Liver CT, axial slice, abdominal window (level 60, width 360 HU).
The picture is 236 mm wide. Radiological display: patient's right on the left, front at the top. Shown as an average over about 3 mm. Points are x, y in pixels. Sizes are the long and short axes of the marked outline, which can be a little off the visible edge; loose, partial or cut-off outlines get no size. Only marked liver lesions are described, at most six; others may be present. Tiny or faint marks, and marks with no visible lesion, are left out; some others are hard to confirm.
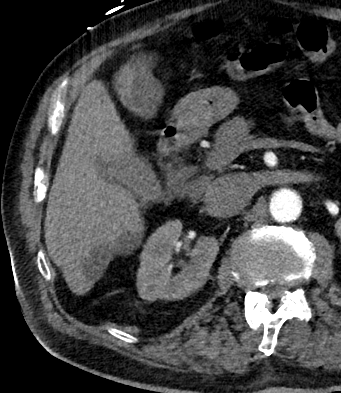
On this image: This slice shows three marked areas, which belong to two liver lesions. (1) Hypoattenuating focal lesion in the liver, at (146, 94). This slice passes near its lower end. (2a) 26 by 17 mm oval hypoattenuating part in the right lobe, at (93, 266). (2b) Oval hypoattenuating part, 19 by 14 mm, in the right hepatic lobe, at (127, 241). Lesion 1's attenuation is about 20 HU; the adjacent liver is about 55 HU.
Summary: Multiple liver lesions. All are hypoattenuating to the liver.